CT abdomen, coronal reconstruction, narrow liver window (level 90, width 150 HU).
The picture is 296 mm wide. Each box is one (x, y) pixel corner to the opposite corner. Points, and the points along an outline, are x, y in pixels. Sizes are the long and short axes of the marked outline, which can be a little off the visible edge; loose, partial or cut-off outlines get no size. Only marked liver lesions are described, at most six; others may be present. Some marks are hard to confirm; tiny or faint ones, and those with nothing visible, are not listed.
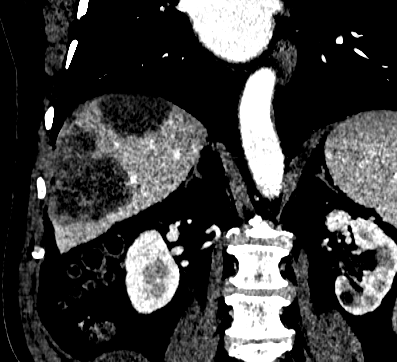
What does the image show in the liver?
Two focal liver lesions are marked on this plane. (1) 75 by 62 mm hypoattenuating lesion in the right hepatic lobe, outline 75,126 94,134 97,150 100,153 112,155 118,159 128,174 129,180 134,188 129,203 112,215 96,221 81,220 61,224 54,219 50,212 50,189 53,183 52,166 59,138 62,134. (2) Hypoattenuating lesion, 55 by 34 mm, in the right liver lobe, outline 117,92 134,92 135,94 154,95 155,97 162,98 170,103 171,106 168,117 155,132 148,134 147,136 120,137 102,124 100,111 98,108 98,102 101,98 105,97 106,95 116,94.
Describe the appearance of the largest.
Lesion 1 is hypoattenuating to the liver parenchyma by about 60 HU (40 versus 100 HU). Its attenuation is heterogeneous, from about 10 to 70 HU.